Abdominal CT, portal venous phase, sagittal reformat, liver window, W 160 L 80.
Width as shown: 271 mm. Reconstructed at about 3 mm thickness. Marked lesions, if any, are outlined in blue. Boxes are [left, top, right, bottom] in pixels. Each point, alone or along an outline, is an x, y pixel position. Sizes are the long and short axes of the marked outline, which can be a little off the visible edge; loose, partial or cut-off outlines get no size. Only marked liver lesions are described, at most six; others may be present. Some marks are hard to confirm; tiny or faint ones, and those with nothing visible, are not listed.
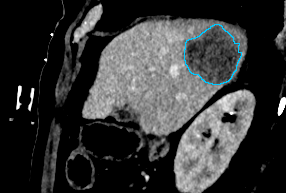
Poorly enhancing, hypoattenuating lesion in the right hepatic lobe, posteriorly, about 5.6 x 5.3 cm. Its attenuation is about 40 HU; the adjacent liver is about 85 HU.